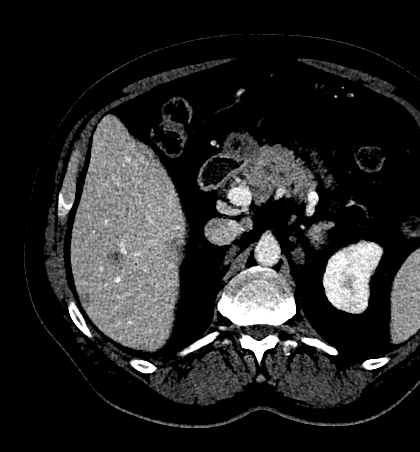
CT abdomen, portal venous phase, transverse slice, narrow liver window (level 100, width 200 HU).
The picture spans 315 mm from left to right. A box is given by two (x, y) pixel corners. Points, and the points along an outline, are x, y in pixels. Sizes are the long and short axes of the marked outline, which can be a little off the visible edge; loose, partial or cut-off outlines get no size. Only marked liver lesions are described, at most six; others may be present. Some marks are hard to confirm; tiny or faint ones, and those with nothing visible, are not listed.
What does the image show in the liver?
Three marked liver lesions are seen on this slice. (1) 1.0 x 0.9 cm rounded hypoattenuating lesion in the right lobe, within (108, 252)-(121, 263). (2) 1.0 x 0.8 cm hypoattenuating lesion in the right lobe, within (170, 240)-(181, 252). (3) Hypoattenuating lesion, in the right lobe, posteriorly, at (86, 299). This slice passes near its lower end.
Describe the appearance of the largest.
Lesion 1's attenuation is about 70 HU; the adjacent liver is about 115 HU.